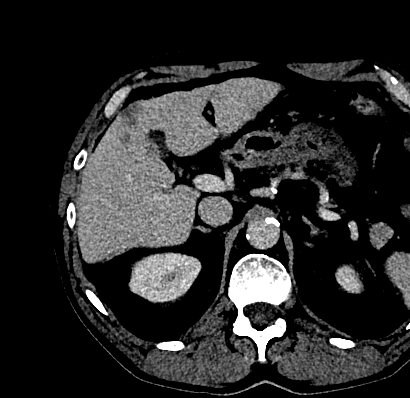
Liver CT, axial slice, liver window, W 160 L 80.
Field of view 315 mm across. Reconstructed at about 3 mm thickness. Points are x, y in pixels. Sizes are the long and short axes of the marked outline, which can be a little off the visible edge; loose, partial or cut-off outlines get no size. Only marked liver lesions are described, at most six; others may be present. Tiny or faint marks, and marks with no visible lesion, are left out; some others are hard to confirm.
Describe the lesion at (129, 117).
Hypoattenuating focal lesion in the right lobe, about 1.7 x 1.3 cm. It is hypoattenuating to the liver parenchyma by about 25 HU (60 versus 85 HU).
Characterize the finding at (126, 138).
Hypoattenuating focal lesion in the right lobe, about 0.8 cm. At this size it is too small to characterize.